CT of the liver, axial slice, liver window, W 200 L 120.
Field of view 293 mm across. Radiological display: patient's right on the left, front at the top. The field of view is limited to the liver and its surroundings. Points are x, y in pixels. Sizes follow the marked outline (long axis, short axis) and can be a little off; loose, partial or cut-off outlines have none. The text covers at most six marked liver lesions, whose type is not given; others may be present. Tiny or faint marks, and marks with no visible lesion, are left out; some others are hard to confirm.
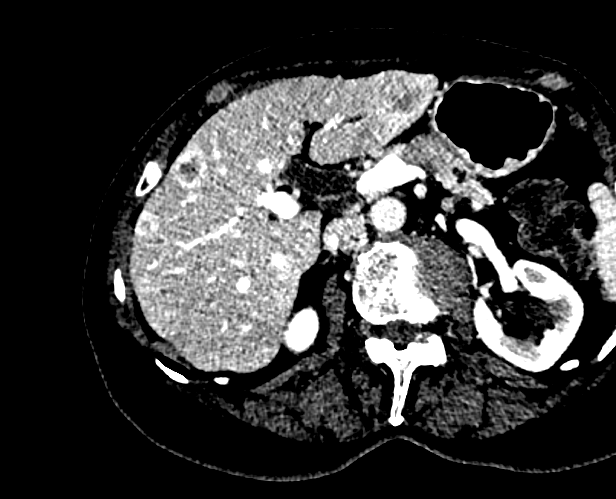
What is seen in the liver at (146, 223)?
Oval slightly hyperattenuating lesion in the right lobe, subcapsular, about 1.0 x 0.7 cm. Its attenuation is about 165 HU; the adjacent liver is about 150 HU.
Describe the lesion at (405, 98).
Hypoattenuating lesion in the left hepatic lobe, about 1.7 x 1.4 cm. It is hypoattenuating to the liver parenchyma by about 30 HU (135 versus 165 HU).
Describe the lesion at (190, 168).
Hypoattenuating focal lesion in the right hepatic lobe. Its attenuation is about 95 HU; the adjacent liver is about 150 HU.